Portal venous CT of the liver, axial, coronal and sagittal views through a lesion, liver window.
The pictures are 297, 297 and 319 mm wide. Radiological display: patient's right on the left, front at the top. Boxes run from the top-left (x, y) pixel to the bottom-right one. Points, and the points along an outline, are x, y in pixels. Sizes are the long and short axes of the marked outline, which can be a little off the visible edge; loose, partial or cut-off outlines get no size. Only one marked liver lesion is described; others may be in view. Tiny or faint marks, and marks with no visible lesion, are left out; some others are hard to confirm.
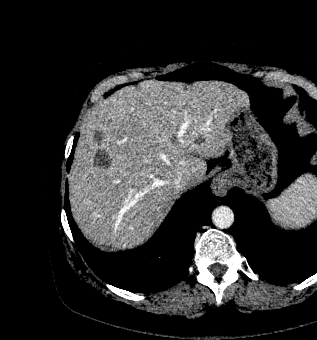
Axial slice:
This slice shows a rounded poorly enhancing, hypoattenuating lesion in the right liver lobe, about 19 x 17 mm. It is hypoattenuating to the liver parenchyma by about 55 HU (40 versus 95 HU). Outline: 99,150 106,152 110,158 110,164 106,168 98,167 94,165 94,157 97,151.
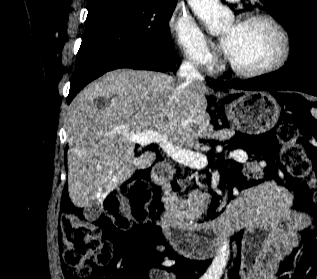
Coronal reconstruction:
16 x 13 mm. Its edge follows 99,96 104,96 109,98 109,105 107,107 98,108 96,106 94,99.
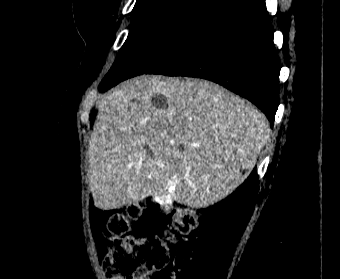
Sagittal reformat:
18 x 15 mm. Its outline runs through 156,93 162,94 166,97 168,103 166,108 164,109 156,108 151,104 150,100 152,96.
Conclusion: The lesion spans 16 mm transverse, 18 mm anteroposterior and 16 mm craniocaudal, volume about 2.3 mL.